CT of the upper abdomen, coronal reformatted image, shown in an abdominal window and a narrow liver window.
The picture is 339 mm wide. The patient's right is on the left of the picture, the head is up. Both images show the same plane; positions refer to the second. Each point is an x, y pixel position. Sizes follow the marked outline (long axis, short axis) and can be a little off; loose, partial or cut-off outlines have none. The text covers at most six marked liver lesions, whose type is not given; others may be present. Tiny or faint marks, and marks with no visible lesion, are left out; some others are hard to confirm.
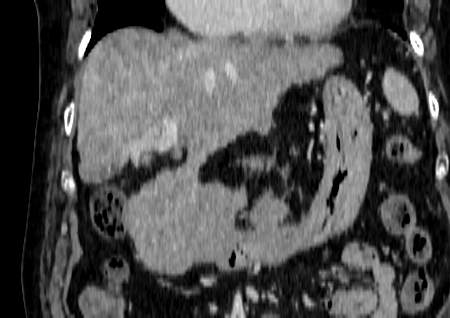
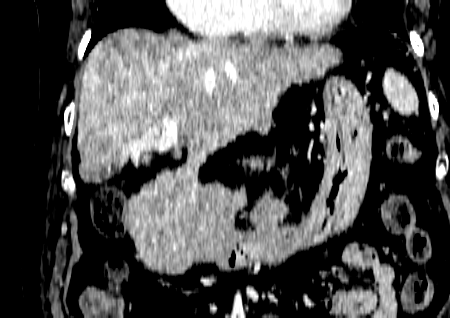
{"findings": "This plane shows a large hypoattenuating lesion mainly in the right lobe.", "appearance": "It is hypoattenuating to the liver parenchyma by about 20 HU (70 versus 90 HU). It may consist of adjoining lesions.", "position": "(116, 51).", "impression": "Large hypoattenuating lesion mainly in the right lobe on this plane."}